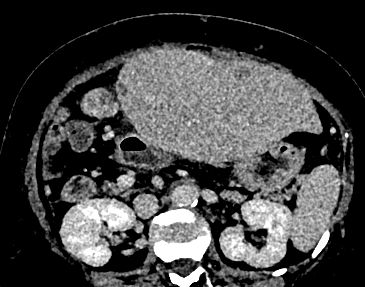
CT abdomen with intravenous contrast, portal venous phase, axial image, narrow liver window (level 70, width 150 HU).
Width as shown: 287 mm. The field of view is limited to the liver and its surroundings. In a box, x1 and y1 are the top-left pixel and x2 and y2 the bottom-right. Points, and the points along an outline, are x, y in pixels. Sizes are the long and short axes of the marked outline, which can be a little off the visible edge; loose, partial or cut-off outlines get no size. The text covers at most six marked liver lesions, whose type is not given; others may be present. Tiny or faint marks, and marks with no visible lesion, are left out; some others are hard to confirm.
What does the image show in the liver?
A rounded hypoattenuating lesion is seen in the liver; it measures about 1.1 x 1.0 cm on this slice.
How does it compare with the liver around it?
It measures about 60 HU against about 80 HU in the liver around it.
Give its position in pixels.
Position: x1=235 y1=66 x2=248 y2=79.